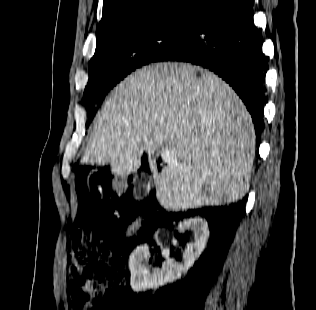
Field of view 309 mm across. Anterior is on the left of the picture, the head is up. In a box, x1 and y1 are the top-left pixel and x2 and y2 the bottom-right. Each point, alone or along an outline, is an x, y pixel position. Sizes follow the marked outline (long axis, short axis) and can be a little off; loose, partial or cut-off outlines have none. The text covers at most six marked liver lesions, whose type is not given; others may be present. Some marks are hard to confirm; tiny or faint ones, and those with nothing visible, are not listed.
Portal venous abdominal CT, sagittal reconstruction, narrow liver window (level 70, width 160 HU).
{"findings": "At least two marked liver lesions are seen on this plane. (1) Hypoattenuating lesion, in the right hepatic lobe, at (206, 193). (2) Hypoattenuating lesion in the right lobe, at (198, 74). Only its margin lies in this plane.", "appearance": "Lesion 1 measures about 70 HU against about 90 HU in the liver around it. Its outline is notched, as when neighboring lesions touch.", "impression": "Multiple liver lesions in the right lobe."}